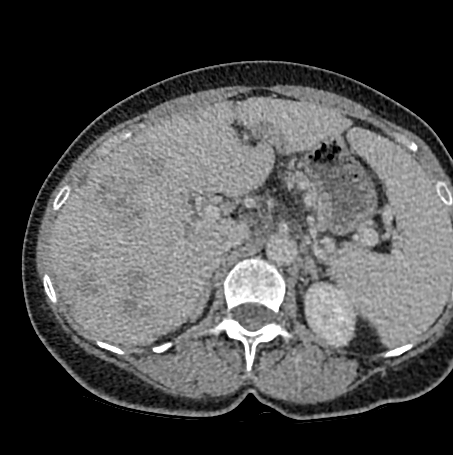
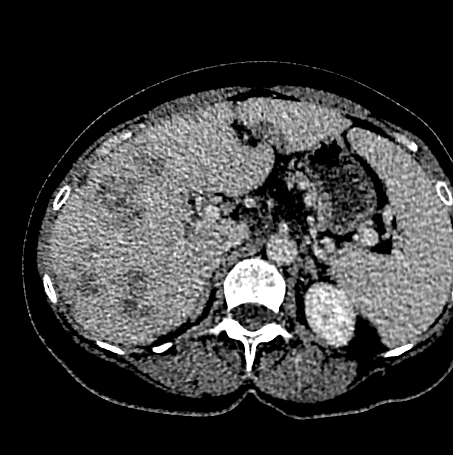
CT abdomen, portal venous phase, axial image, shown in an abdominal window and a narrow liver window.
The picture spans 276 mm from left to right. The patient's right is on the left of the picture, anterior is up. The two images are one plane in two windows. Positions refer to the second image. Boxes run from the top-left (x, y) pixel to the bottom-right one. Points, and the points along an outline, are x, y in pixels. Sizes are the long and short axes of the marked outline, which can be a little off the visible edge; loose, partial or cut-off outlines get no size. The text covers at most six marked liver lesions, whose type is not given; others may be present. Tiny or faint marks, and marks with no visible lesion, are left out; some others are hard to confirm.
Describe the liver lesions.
There are four marked areas on this slice; they are parts of two liver lesions. (1a) Hypoattenuating part, mainly in the right lobe, at (116, 193). (1b) 29 by 17 mm oval hypoattenuating part in the right liver lobe, within (120, 269) to (147, 316). (2) Hypoattenuating lesion in the left hepatic lobe, at (276, 139). (1c) Hypoattenuating part, 18 by 14 mm, in the right liver lobe, within (72, 273) to (100, 295).
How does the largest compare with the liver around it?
Part 1a is hypoattenuating to the liver parenchyma by about 20 HU (70 versus 90 HU). It shows heterogeneous contrast enhancement, from about 40 to 100 HU. Its outline is notched, as when neighboring lesions touch.